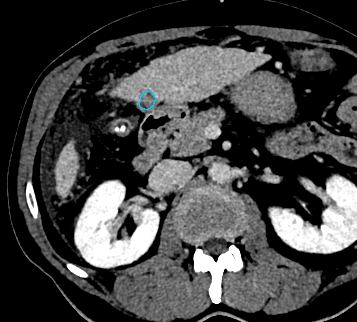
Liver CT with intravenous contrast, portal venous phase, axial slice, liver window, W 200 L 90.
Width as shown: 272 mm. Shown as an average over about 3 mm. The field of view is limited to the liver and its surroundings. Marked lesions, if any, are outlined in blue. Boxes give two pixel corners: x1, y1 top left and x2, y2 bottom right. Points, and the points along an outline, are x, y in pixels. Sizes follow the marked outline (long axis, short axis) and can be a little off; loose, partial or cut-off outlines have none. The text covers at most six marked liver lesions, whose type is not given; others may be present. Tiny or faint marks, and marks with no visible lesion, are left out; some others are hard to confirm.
{"findings": "There is an oval hypoattenuating lesion in the liver, measuring about 1.3 x 1.0 cm.", "appearance": "Its attenuation is about 85 HU; the adjacent liver is about 110 HU.", "impression": "Oval hypoattenuating lesion in the liver, up to 1.3 cm here."}